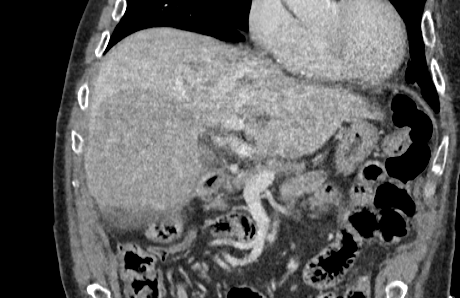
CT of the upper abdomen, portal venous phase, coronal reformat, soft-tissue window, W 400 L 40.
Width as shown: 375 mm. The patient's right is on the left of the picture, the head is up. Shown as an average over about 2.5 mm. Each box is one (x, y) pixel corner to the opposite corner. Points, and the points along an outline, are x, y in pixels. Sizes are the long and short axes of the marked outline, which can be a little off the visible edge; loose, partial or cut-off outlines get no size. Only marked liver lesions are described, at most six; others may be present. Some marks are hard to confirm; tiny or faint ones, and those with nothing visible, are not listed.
On this image: This plane shows at least three marked liver lesions. (1) Large hypoattenuating lesion in the right hepatic lobe, at (136, 171). (2) Hypoattenuating lesion, in the right lobe, at (147, 51). (3) Hypoattenuating focal lesion, in the left hepatic lobe, at (291, 151). Lesion 1 measures about 80 HU against about 105 HU in the liver around it.
IMPRESSION: Multiple liver lesions in both lobes. All are hypoattenuating to the liver.